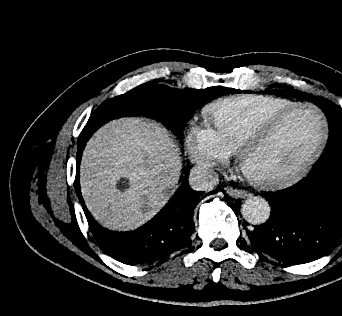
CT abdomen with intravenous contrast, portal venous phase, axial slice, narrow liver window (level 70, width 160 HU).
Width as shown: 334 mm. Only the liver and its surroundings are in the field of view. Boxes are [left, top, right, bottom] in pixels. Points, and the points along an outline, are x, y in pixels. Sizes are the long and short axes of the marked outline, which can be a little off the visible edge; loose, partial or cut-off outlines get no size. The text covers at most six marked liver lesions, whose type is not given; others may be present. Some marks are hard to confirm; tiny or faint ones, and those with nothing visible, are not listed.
This slice shows three marked liver lesions. (1) 14 x 14 mm hypoattenuating focal lesion in the right hepatic lobe, outline 121,177 126,178 129,182 128,188 123,191 119,190 116,187 116,182. (2) Hypoattenuating lesion, 16 x 11 mm, in the right hepatic lobe, outline 143,197 146,198 147,203 149,204 151,208 147,212 143,212 141,210 141,206 144,202. (3) Hypoattenuating focal lesion, 7 mm, in the right hepatic lobe, outline 167,188 171,189 171,192 169,194 167,194 165,192 165,190. Lesion 1 measures about 25 HU against about 85 HU in the liver around it. It is well circumscribed.